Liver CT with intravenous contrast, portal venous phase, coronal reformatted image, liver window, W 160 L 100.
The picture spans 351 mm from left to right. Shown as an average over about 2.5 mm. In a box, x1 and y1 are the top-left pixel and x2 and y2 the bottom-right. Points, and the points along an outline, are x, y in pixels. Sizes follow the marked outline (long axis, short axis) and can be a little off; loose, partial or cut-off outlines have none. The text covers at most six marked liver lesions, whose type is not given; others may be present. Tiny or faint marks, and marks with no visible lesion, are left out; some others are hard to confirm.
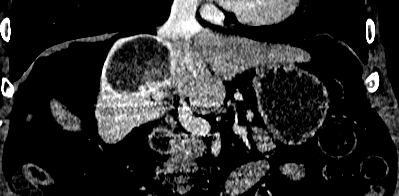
Description: Hypoattenuating lesion in the liver, about 63 by 48 mm. It is hypoattenuating to the liver parenchyma by about 80 HU (45 versus 125 HU). It is partially enhancing, ranging from about 20 to 85 HU. Its margin is well defined. Its outline runs through 139,36 148,36 149,38 155,39 163,45 165,45 168,50 169,61 168,74 160,81 154,81 143,85 139,89 140,95 114,95 112,86 107,81 106,77 106,67 108,61 118,45 125,41 138,38.
Summary: Hypoattenuating lesion in the liver, up to 6.3 cm here.